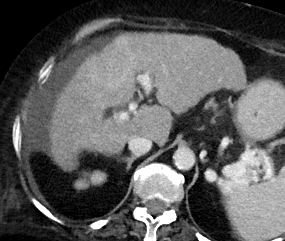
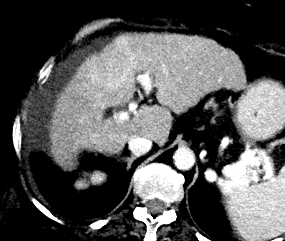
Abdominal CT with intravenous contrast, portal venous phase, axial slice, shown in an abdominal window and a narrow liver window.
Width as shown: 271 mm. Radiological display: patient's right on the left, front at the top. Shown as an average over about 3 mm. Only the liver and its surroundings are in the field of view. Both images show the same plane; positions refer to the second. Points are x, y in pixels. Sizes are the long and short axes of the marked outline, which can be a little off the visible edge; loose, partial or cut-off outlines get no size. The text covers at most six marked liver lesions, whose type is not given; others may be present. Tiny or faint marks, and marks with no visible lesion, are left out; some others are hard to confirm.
This slice shows a slightly hyperattenuating mass in the liver. Its attenuation is about 100 HU; the adjacent liver is about 85 HU. Position: (106, 74).